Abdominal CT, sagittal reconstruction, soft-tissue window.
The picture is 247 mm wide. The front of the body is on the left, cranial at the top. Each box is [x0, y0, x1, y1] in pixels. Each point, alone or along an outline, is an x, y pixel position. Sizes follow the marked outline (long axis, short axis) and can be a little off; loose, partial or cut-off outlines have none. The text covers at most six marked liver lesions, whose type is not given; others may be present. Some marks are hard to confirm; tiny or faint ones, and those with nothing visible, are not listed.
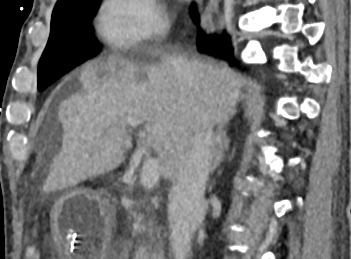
This plane shows two marked areas that join into one lesion outside it. (1a) Hypoattenuating part, in the left hepatic lobe, at (103, 69). This plane passes near its edge. (1b) Hypoattenuating part, in the liver, at (141, 75). Only its margin lies in this plane. Part 1a is hypoattenuating to the liver parenchyma by about 30 HU (65 versus 95 HU).